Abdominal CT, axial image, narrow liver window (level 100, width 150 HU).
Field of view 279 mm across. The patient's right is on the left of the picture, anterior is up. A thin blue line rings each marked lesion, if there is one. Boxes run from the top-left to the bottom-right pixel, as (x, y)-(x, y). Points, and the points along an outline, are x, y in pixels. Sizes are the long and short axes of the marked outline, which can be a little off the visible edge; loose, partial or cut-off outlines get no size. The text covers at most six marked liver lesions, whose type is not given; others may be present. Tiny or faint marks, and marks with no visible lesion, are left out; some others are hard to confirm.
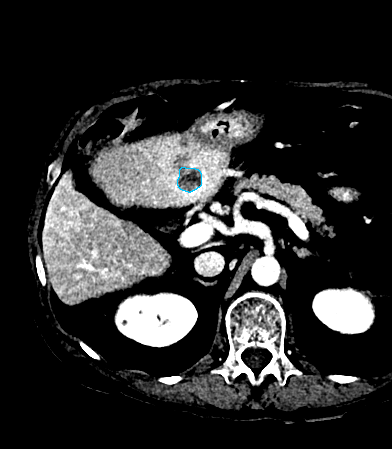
This slice shows a rounded hypoattenuating focal lesion in the liver, about 1.8 x 1.7 cm. It measures about 70 HU against about 145 HU in the liver around it.